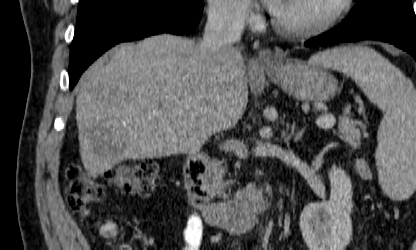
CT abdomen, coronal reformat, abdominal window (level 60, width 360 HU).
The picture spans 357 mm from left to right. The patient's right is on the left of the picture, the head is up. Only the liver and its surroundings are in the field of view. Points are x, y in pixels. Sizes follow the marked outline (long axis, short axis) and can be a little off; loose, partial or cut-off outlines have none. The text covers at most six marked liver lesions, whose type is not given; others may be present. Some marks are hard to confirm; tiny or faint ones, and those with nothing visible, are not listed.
Hypoattenuating mass lesion in the right hepatic lobe, about 40 by 38 mm. It is hypoattenuating to the liver parenchyma by about 25 HU (50 versus 75 HU).